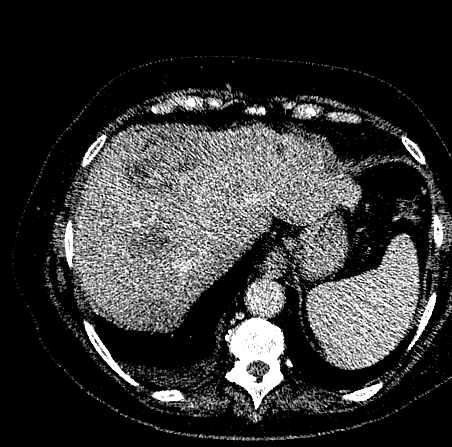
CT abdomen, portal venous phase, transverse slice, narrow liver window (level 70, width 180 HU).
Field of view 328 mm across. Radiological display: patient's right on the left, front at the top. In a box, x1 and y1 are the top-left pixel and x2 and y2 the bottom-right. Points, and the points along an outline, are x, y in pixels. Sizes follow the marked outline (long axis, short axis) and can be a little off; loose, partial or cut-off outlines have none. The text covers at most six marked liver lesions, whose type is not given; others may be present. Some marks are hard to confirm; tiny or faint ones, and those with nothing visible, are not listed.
Findings: This slice shows at least four marked liver lesions. (1) Hypoattenuating lesion, 6.1 x 4.7 cm, in the liver, within x1=127 y1=130 x2=206 y2=195. (2) Hypoattenuating lesion, mostly in the right hepatic lobe, at (153, 238). (3) 3.3 x 2.0 cm hypoattenuating lesion in the right lobe, posteriorly, within x1=127 y1=299 x2=172 y2=326. (4) Hypoattenuating focal lesion, 0.7 cm, in the left lobe, within x1=276 y1=145 x2=283 y2=153. Lesion 4 is too small to characterize. Lesion 1's attenuation is about 65 HU; the adjacent liver is about 85 HU.
IMPRESSION: Multiple liver lesions in both lobes. All are hypoattenuating to the liver.